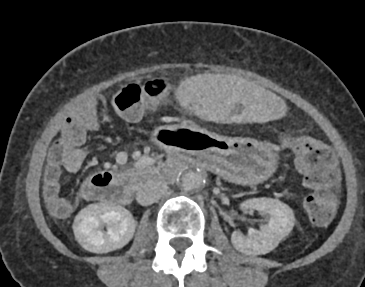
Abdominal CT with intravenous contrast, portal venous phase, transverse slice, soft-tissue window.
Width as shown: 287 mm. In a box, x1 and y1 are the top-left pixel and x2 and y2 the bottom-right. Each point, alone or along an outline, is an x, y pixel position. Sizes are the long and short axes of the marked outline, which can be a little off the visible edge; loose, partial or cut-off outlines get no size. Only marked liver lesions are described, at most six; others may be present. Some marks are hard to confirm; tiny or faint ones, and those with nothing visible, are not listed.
FINDINGS: This slice shows a hypoattenuating, poorly enhancing lesion in the liver, about 11 x 9 mm. It is hypoattenuating to the liver parenchyma by about 40 HU (45 versus 85 HU). Location on the image: x1=231 y1=103 x2=243 y2=114.
Conclusion: Hypoattenuating, poorly enhancing lesion in the liver, up to 1.1 cm here.